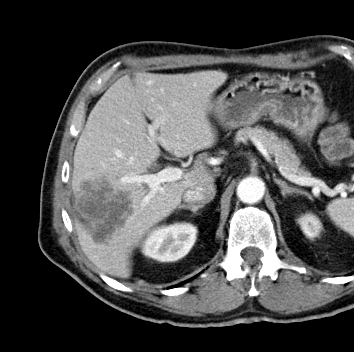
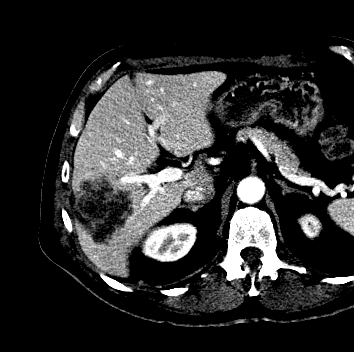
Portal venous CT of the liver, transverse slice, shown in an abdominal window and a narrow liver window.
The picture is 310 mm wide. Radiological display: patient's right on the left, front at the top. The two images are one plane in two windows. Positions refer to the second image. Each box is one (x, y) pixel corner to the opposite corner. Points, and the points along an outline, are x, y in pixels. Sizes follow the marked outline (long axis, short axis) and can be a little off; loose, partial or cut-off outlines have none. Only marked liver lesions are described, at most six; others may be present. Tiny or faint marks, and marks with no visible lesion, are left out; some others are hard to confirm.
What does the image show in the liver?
Rounded hypoattenuating, poorly enhancing mass lesion in the right hepatic lobe, about 59 x 54 mm.
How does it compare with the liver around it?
It is hypoattenuating to the liver parenchyma by about 70 HU (45 versus 115 HU).
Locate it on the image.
Location on the image: (71, 176) to (132, 242).